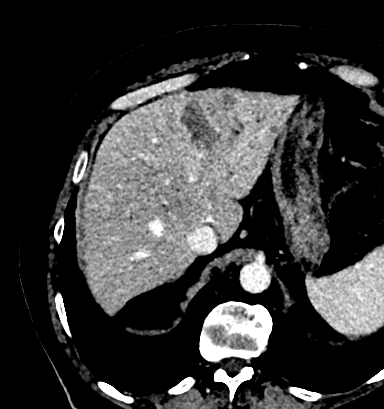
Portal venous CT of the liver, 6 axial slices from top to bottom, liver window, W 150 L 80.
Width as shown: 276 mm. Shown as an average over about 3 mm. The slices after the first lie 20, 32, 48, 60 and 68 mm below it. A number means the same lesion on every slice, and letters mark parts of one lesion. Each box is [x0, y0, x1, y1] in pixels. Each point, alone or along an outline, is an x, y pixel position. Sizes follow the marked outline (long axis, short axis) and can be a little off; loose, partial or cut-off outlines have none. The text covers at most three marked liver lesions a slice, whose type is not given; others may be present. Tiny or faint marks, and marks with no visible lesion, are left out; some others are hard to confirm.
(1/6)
(1) A lobulated hypoattenuating mass lesion is seen in the left hepatic lobe. It is larger on the slices below. It is hypoattenuating to the liver parenchyma by about 25 HU (75 versus 100 HU). It enhances unevenly, from about 45 to 100 HU. Position: (195, 117).
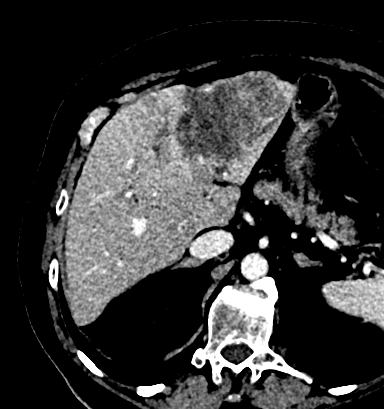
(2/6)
One marked liver lesion appears as two separate parts on this slice. (1a) 87 by 62 mm hypoattenuating, poorly enhancing part in the left hepatic lobe, subcapsular, within [174, 72, 286, 160]. (1b) Hypoattenuating part in the liver, at (163, 132). Part 1a's attenuation is about 60 HU; the adjacent liver is about 95 HU.
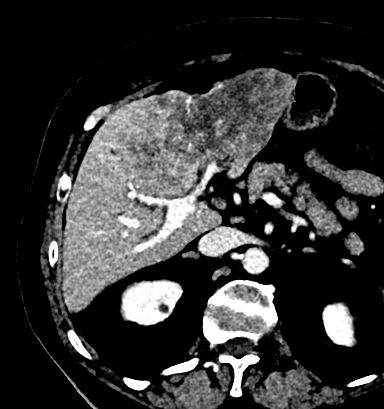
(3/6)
(1) This slice shows a large hypoattenuating lesion mainly in the left lobe, subcapsular. It is hypoattenuating to the liver parenchyma by about 30 HU (60 versus 90 HU). It enhances only in part, measuring from about 35 to 90 HU. It lies at (238, 114).
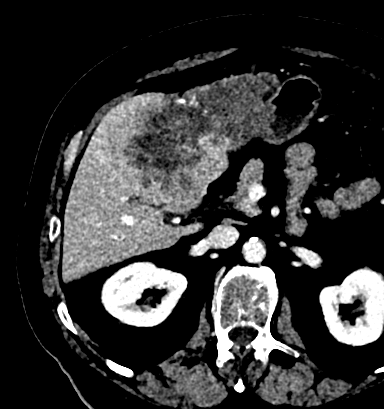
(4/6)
(1) A large hypoattenuating lesion is seen in the liver. It measures about 55 HU against about 95 HU in the liver around it. It is partially enhancing, ranging from about 30 to 90 HU. Position: (166, 148).
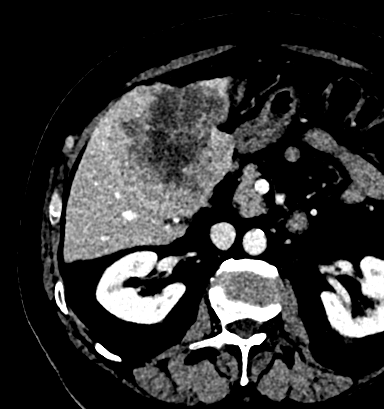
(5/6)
(1) There is a large hypoattenuating mass in the liver. It measures about 55 HU against about 100 HU in the liver around it. It is partially enhancing, ranging from about 25 to 90 HU. Location on the image: (167, 145).
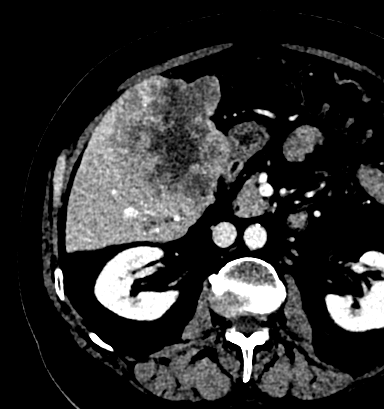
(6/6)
(1) Hypoattenuating mass lesion in the liver, about 97 by 85 mm. It is hypoattenuating to the liver parenchyma by about 40 HU (60 versus 100 HU). It is partially enhancing, ranging from about 25 to 95 HU. It lies within [109, 79, 226, 208].
Summary: Marked liver lesions in both lobes; areas that are separate on one slice join above or below it.